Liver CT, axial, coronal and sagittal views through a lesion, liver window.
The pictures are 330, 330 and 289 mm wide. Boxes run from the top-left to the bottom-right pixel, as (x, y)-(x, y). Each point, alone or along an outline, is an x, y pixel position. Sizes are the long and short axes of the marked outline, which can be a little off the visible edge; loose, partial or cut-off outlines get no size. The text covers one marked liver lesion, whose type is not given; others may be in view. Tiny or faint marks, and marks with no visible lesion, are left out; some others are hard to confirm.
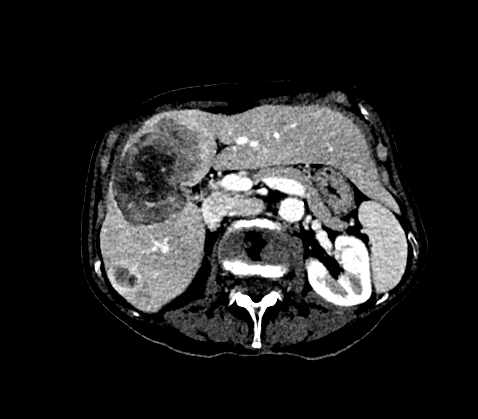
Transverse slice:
There is an ovoid hypoattenuating lesion mostly in the right hepatic lobe, measuring about 78 x 54 mm. It measures about 80 HU against about 145 HU in the liver around it. Its attenuation is heterogeneous, from about 30 to 120 HU. Its margin is well defined. It lies within (112, 118)-(200, 224).
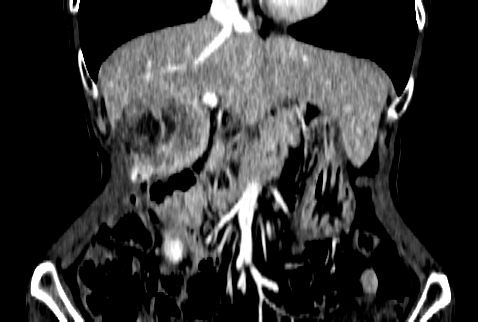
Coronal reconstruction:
60 x 51 mm. Location on the image: (115, 90)-(199, 167).
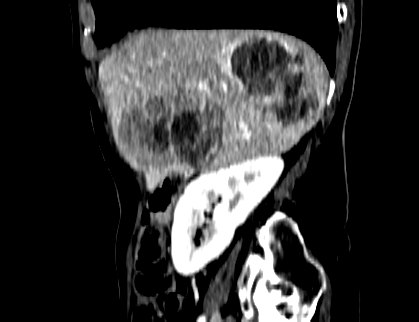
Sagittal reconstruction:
74 x 52 mm. Location on the image: (118, 90)-(223, 167).
Summary: The lesion is 6.3 x 7.7 x 5.6 cm in extent (transverse x anteroposterior x craniocaudal), about 110 mL.